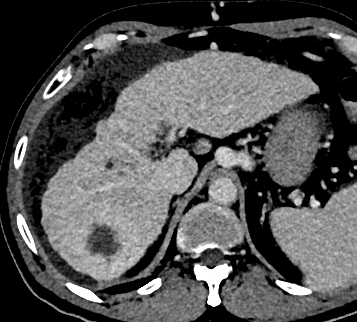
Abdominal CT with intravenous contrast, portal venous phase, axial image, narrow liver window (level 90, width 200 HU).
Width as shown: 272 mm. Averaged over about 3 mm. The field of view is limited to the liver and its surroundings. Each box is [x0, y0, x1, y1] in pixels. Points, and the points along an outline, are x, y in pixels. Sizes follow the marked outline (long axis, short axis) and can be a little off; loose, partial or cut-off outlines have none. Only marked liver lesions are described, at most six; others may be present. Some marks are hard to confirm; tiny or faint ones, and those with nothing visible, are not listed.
Poorly enhancing, hypoattenuating focal lesion in the right liver lobe, posteriorly. It is larger on the slices below. It measures about 40 HU against about 120 HU in the liver around it. Location on the image: (102, 238).